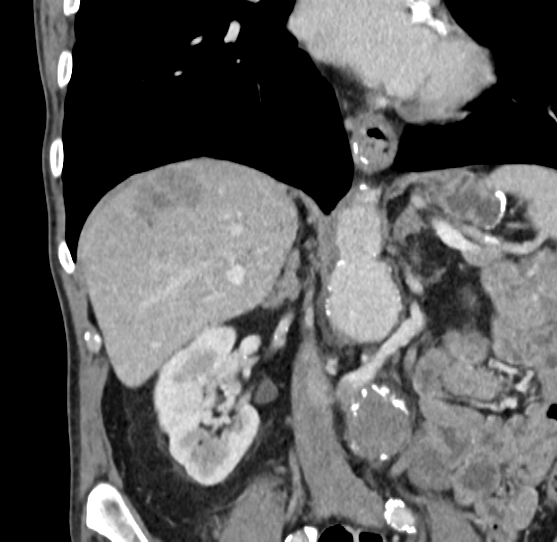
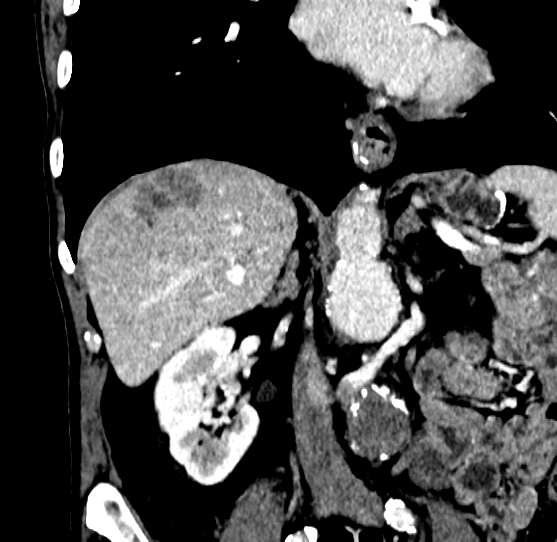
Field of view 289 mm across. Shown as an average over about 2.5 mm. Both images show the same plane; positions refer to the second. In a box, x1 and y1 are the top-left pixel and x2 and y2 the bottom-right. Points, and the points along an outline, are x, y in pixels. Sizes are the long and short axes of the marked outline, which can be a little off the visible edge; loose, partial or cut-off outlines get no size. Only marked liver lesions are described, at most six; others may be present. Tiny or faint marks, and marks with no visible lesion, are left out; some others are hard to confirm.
CT abdomen, portal venous phase, coronal reformatted image, shown in an abdominal window and a narrow liver window.
Description: This plane shows a hypoattenuating mass lesion in the right liver lobe, subcapsular, about 3.8 x 2.5 cm. It measures about 70 HU against about 100 HU in the liver around it. Its edge follows 174,166 188,168 196,175 203,189 201,201 194,207 177,207 166,213 157,223 148,225 139,219 134,209 136,183 144,175 158,172 163,168 173,168.
Conclusion: Hypoattenuating mass lesion in the right liver lobe, up to 3.8 cm here.